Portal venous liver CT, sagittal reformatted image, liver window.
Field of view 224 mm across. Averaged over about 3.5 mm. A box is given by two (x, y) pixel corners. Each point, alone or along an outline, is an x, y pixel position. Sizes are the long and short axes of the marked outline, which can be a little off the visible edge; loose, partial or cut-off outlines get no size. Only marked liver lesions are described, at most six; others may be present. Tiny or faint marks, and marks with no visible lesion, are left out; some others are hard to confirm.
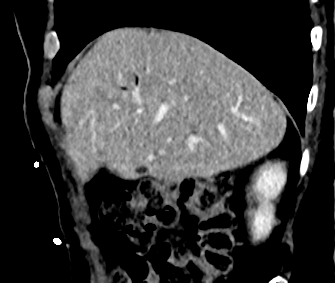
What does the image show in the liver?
There is a hypoattenuating lesion in the right liver lobe, measuring about 8 by 6 mm. It is too small to characterize.
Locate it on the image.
Position: (135, 166)-(147, 174).